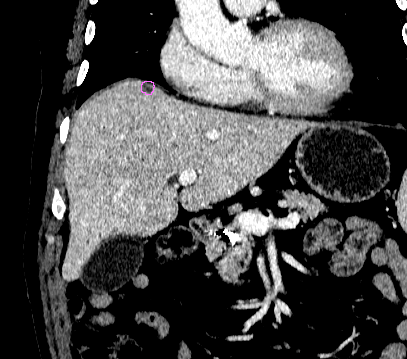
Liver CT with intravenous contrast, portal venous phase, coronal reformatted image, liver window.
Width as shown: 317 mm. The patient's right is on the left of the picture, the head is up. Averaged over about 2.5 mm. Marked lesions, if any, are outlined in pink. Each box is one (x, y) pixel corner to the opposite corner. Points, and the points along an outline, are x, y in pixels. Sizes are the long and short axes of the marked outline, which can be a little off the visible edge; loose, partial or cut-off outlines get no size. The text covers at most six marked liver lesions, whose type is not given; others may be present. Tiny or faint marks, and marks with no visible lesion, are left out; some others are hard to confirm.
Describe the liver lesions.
A round hypoattenuating lesion is seen in the right liver lobe, subcapsular; it measures about 10 by 9 mm on this plane.
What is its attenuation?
It measures about 40 HU against about 90 HU in the liver around it.